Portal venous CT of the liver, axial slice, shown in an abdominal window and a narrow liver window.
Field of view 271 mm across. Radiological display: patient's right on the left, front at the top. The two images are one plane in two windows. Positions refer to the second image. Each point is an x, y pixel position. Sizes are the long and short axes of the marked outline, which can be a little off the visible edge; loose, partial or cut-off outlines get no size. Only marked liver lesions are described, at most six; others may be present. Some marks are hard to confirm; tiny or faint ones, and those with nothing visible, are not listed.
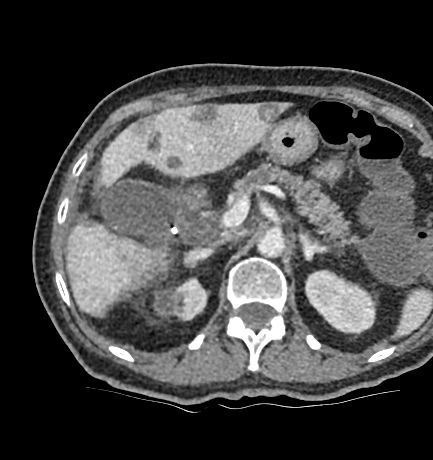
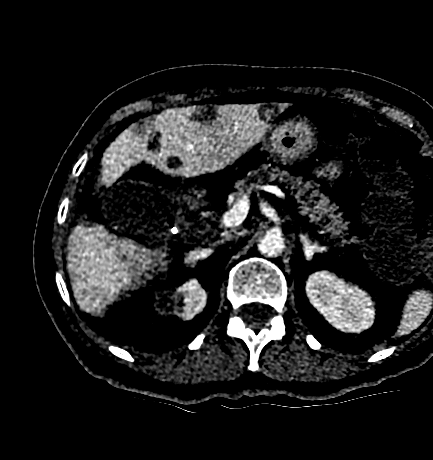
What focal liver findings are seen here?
At least three marked liver lesions are seen on this slice. (1) Oval hypoattenuating, poorly enhancing lesion, 1.8 x 1.3 cm, in the liver, abutting the liver capsule, at (205, 116). (2) Hypoattenuating lesion, 1.3 x 1.1 cm, in the left hepatic lobe, at (267, 112). (3) Hypoattenuating lesion, 0.8 cm, in the liver, at (173, 162).
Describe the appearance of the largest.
Lesion 1's attenuation is about 50 HU; the adjacent liver is about 125 HU.